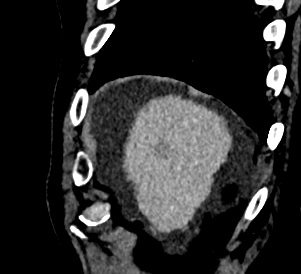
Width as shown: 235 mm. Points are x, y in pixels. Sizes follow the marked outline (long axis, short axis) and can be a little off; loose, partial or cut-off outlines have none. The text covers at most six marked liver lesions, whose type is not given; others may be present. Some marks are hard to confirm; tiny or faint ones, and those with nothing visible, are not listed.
Portal venous liver CT, sagittal reformat, liver window, W 200 L 80.
{"findings": "Round hypoattenuating focal lesion in the right hepatic lobe, about 1.5 x 1.5 cm.", "appearance": "It measures about 80 HU against about 100 HU in the liver around it.", "impression": "Round hypoattenuating focal lesion in the right hepatic lobe, 1.5 cm on this plane."}